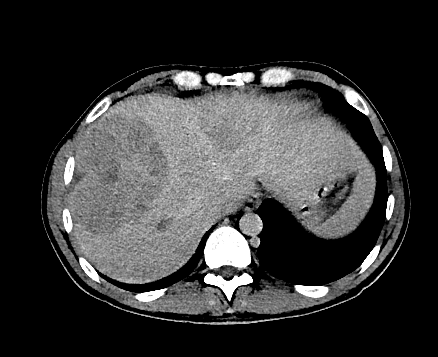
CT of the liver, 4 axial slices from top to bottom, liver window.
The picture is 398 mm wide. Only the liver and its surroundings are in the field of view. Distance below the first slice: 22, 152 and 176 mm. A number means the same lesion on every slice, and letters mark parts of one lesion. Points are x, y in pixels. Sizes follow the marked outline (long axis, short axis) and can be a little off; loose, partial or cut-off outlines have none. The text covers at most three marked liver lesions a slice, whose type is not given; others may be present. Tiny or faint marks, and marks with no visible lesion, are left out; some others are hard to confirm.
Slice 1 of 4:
Three focal liver lesions are marked on this slice. (1) Ovoid slightly hypoattenuating lesion, 115 x 85 mm, mostly in the right hepatic lobe, at (120, 169). (2) Lobulated nearly isoattenuating lesion in the left liver lobe, at (227, 130). (3) 15 x 10 mm hypoattenuating lesion in the right hepatic lobe, at (163, 224). Lesion 1 is hypoattenuating to the liver parenchyma by about 15 HU (60 versus 75 HU).
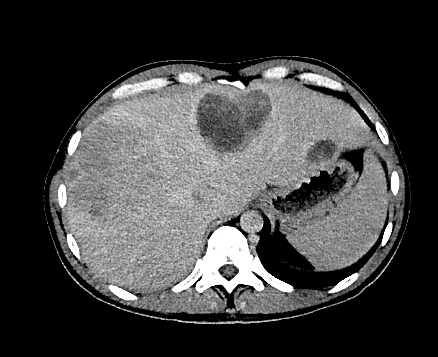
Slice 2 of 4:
This slice shows at least three marked liver lesions. (2) 70 x 59 mm hypoattenuating mass lesion in the left lobe, at (227, 124). (4) 29 x 19 mm oval hypoattenuating focal lesion in the left lobe, at (323, 150). (5) 10 x 8 mm hypoattenuating lesion in the liver, at (197, 196). Lesion 2 is hypoattenuating to the liver parenchyma by about 40 HU (40 versus 80 HU).
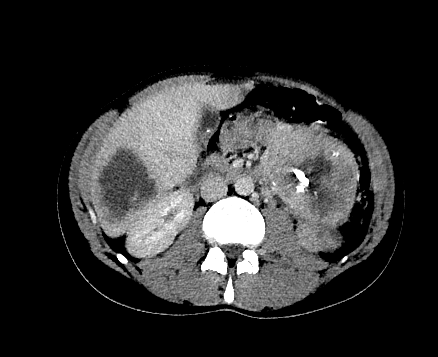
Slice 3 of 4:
(6) Hypoattenuating mass in the right lobe, about 68 x 55 mm. It measures about 30 HU against about 80 HU in the liver around it.
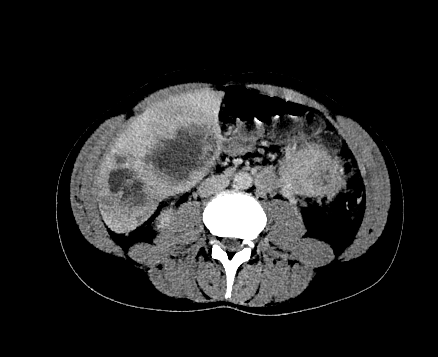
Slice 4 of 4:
Two focal liver lesions are marked on this slice. (7) Large hypoattenuating lesion in the liver, at (175, 158). (6) 51 x 30 mm hypoattenuating mass lesion in the right hepatic lobe, at (127, 188). Lesion 7's attenuation is about 35 HU; the adjacent liver is about 75 HU.
Conclusion: These slices show seven marked liver lesions in both lobes.